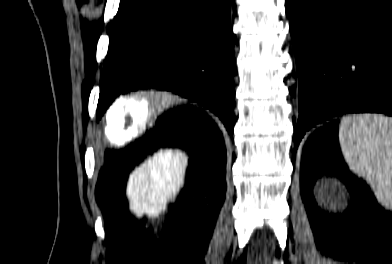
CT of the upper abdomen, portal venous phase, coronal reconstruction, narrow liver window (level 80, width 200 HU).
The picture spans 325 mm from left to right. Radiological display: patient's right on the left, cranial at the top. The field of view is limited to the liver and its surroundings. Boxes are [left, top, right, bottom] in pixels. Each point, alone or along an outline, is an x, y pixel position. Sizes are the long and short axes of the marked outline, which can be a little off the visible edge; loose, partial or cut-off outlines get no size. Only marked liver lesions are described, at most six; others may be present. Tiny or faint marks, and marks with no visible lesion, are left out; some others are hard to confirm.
Large lesion in the right lobe. Position: (124, 117).